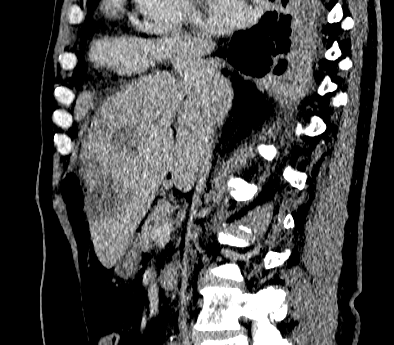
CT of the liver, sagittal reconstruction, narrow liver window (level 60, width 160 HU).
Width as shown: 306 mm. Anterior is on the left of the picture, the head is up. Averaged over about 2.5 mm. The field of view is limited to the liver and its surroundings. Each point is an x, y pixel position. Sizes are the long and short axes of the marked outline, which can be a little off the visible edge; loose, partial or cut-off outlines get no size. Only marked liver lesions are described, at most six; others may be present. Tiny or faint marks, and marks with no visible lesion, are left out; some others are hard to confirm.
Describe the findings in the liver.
This plane shows two marked areas that join into one lesion outside it. (1a) Hypoattenuating part, mainly in the left lobe, subcapsular, at (102, 197). (1b) 24 by 20 mm hypoattenuating part mainly in the left lobe, at (125, 139).
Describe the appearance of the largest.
Part 1a is hypoattenuating to the liver parenchyma by about 30 HU (45 versus 75 HU).